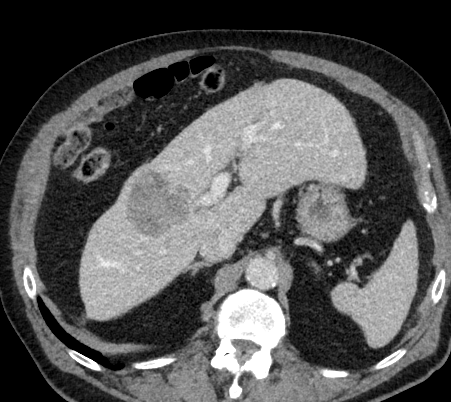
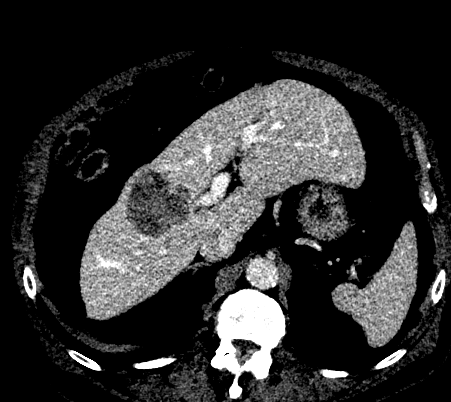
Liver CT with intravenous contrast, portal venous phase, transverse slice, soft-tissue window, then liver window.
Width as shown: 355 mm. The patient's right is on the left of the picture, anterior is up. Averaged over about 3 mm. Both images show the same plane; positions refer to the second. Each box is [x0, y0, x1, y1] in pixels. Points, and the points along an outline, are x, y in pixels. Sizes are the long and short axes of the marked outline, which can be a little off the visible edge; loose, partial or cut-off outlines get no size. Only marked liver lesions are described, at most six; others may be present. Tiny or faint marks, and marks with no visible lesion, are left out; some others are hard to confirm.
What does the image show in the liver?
There is a hypoattenuating mass lesion in the liver, measuring about 53 by 50 mm.
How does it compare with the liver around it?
Its attenuation is about 75 HU; the adjacent liver is about 125 HU.
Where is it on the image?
Its outline runs through 144,171 152,171 160,175 168,183 168,187 171,190 180,186 186,191 188,196 189,211 186,218 179,223 173,224 167,231 157,236 144,234 140,232 127,217 127,204 132,184.